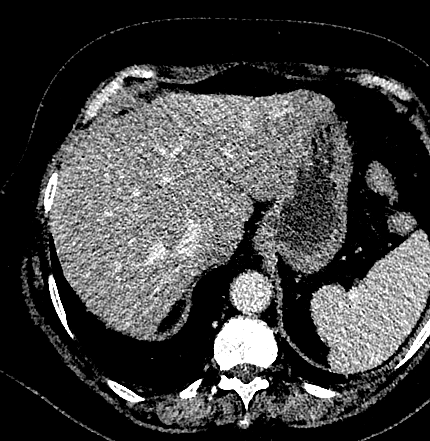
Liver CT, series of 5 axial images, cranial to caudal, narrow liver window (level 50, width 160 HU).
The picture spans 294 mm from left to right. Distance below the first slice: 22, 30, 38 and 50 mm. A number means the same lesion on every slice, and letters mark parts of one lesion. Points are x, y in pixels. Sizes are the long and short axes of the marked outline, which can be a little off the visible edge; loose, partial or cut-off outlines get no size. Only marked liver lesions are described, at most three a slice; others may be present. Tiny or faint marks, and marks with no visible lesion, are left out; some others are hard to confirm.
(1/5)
No liver lesion is outlined on this slice. Liver attenuation is about 60 HU.
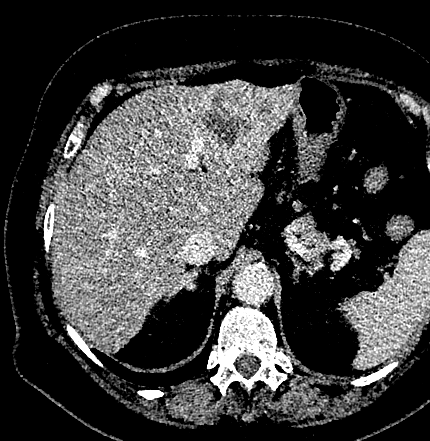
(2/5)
(1) A lobulated hypoattenuating lesion is seen in the left liver lobe. This slice passes near its upper end. It is hypoattenuating to the liver parenchyma by about 40 HU (35 versus 75 HU). It may consist of adjoining lesions. Location on the image: (220, 123).
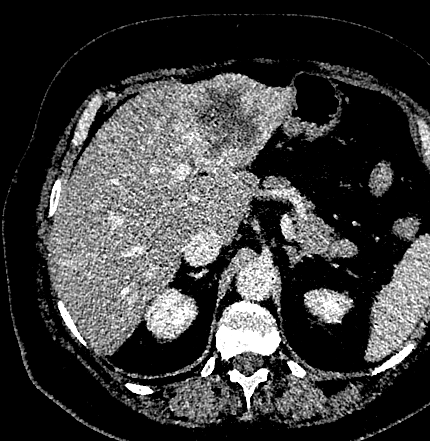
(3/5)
(1) Hypoattenuating lesion in the left lobe, about 56 by 49 mm. It measures about 35 HU against about 70 HU in the liver around it.
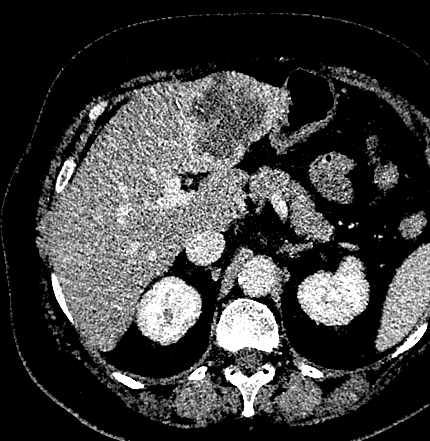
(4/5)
(1) Hypoattenuating lesion in the left liver lobe, about 60 by 49 mm. It measures about 30 HU against about 70 HU in the liver around it.
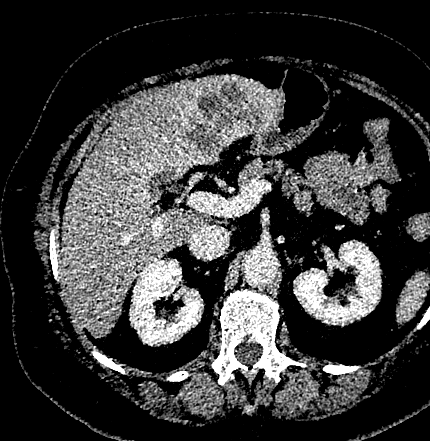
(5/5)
Two focal liver lesions are marked on this slice. (1) Hypoattenuating mass, 55 by 46 mm, in the left liver lobe, at (226, 111). (2) Hypoattenuating focal lesion in the liver, at (157, 181). It is larger on the slices below. Lesion 1 measures about 45 HU against about 70 HU in the liver around it.
Conclusion: Two marked liver lesions are seen on these slices. The largest has a longest axial diameter of 60 mm over all slices, spans 58 mm from top to bottom and holds about 68 mL.